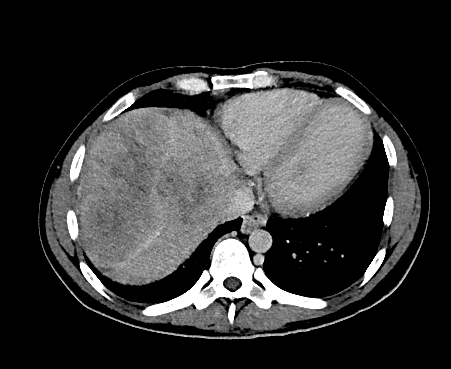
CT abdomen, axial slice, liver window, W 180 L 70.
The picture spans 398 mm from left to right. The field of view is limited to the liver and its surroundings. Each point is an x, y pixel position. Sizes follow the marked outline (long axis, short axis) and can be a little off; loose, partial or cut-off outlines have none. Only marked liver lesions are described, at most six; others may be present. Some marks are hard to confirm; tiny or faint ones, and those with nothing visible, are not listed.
FINDINGS: There is a lobulated mildly hypoattenuating mass in the liver, measuring about 149 by 116 mm overall. It is hypoattenuating to the liver parenchyma by about 15 HU (65 versus 80 HU). It may consist of adjoining lesions.
Impression: Lobulated mildly hypoattenuating mass in the liver, up to 14.9 cm here.